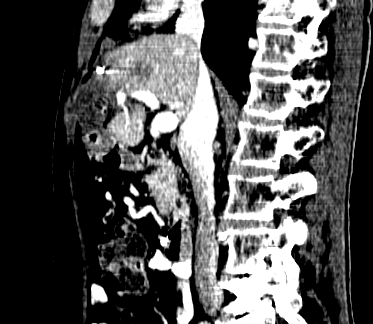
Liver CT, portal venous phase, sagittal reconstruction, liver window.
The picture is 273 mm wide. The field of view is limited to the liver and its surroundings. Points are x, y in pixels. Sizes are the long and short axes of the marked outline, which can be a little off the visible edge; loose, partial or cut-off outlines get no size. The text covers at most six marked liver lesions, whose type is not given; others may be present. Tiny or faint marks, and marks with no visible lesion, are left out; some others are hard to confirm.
Description: This plane shows a rounded hypoattenuating focal lesion in the left lobe, about 16 by 14 mm. Its attenuation is about 70 HU; the adjacent liver is about 105 HU. It lies at (141, 70).
Impression: Rounded hypoattenuating focal lesion in the left lobe, up to 1.6 cm here.